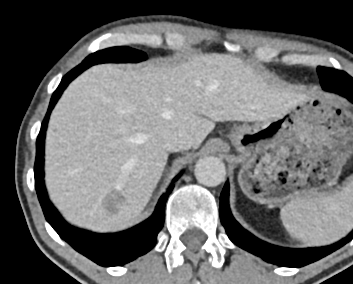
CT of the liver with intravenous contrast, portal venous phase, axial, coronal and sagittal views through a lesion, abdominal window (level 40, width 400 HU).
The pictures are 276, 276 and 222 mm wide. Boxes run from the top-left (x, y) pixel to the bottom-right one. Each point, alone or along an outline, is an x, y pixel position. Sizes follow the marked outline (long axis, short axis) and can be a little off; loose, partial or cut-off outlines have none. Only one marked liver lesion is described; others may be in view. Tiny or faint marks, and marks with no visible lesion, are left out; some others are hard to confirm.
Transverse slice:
A hypoattenuating lesion is seen in the right hepatic lobe, toward the back; it measures about 19 x 16 mm on this slice. It measures about 70 HU against about 115 HU in the liver around it. Outline: 112,191 118,191 125,198 125,201 115,213 107,212 102,204 106,195.
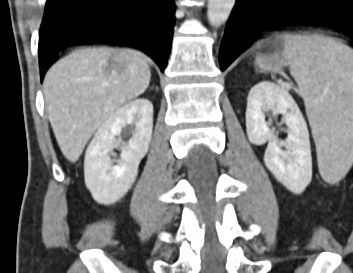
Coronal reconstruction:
21 x 17 mm. Its edge follows 111,52 117,52 121,56 124,60 125,68 124,71 121,73 114,73 113,75 107,77 102,72 102,67 105,63 107,56.
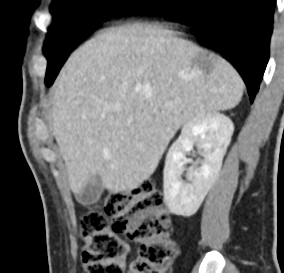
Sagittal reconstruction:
20 x 19 mm. Outline: 198,52 207,52 208,54 213,56 213,67 209,75 207,76 202,76 196,69 192,68 191,66 191,61.
IMPRESSION: The lesion has a longest axial diameter of 20 mm over all slices, spans 21 mm from top to bottom and holds about 3.1 mL.